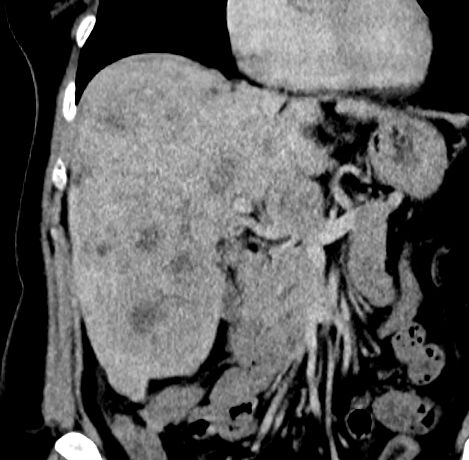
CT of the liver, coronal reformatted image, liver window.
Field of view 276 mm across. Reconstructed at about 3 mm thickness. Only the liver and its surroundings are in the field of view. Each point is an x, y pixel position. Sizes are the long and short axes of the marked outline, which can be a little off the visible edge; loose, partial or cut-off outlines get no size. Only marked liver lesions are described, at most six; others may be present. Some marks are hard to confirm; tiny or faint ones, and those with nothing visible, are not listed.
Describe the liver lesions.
This plane shows eight marked areas, which belong to six liver lesions. (1a) Large slightly hypoattenuating part in the right hepatic lobe, at (181, 244). (1b) Mildly hypoattenuating part in the right hepatic lobe, at (118, 116). (2) Oval hypoattenuating lesion, 28 x 21 mm, in the liver, at (221, 176). (3) Mildly hypoattenuating lesion, in the liver, at (297, 206). Only its margin lies in this plane. (1c) 11 x 10 mm mildly hypoattenuating part in the right lobe, at (173, 116). (4) 10 x 8 mm hypoattenuating lesion in the right liver lobe, at (83, 172).
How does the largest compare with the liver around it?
Part 1a measures about 60 HU against about 70 HU in the liver around it. It could be a cluster of lesions or two adjacent lesions that have merged.